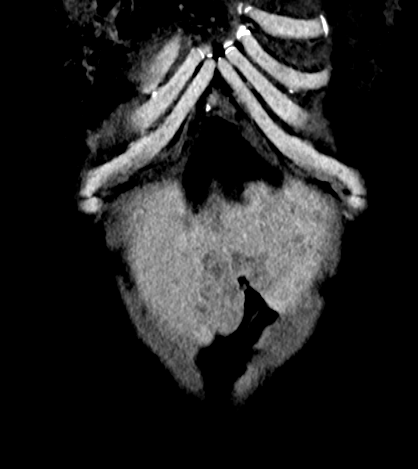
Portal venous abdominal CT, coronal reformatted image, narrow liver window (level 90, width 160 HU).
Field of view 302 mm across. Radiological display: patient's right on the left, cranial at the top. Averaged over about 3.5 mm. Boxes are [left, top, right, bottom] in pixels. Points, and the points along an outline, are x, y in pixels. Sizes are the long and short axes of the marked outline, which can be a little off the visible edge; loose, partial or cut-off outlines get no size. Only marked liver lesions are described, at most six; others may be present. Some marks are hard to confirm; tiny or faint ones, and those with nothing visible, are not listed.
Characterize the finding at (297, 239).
Hypoattenuating focal lesion in the left lobe. Only its margin lies in this plane.
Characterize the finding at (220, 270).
Hypoattenuating lesion in the left liver lobe. It is hypoattenuating to the liver parenchyma by about 20 HU (80 versus 100 HU). It could be a cluster of lesions or two adjacent lesions that have merged.